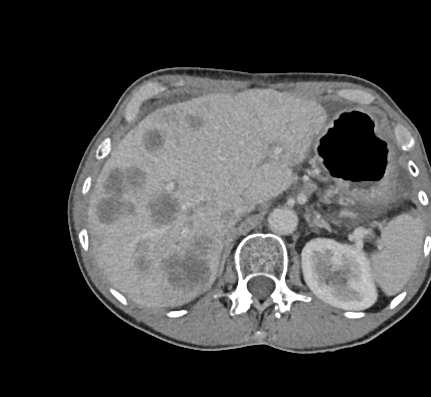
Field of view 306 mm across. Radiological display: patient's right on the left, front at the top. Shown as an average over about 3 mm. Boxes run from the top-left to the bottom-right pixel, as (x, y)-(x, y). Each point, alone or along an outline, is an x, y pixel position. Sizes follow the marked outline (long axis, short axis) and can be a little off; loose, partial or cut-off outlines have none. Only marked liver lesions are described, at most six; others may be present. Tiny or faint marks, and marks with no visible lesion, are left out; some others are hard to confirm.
CT of the liver with intravenous contrast, portal venous phase, transverse slice, soft-tissue window, W 350 L 50.
{"findings": "This slice shows six marked areas, which belong to two liver lesions. (1a) Poorly enhancing, hypoattenuating part, 45 x 35 mm, mainly in the right lobe, outline (202, 234) (207, 235) (213, 241) (213, 247) (209, 255) (211, 271) (209, 282) (203, 288) (193, 292) (184, 292) (172, 287) (159, 269) (160, 262) (171, 254) (181, 252) (195, 236). (2a) Lobulated poorly enhancing, hypoattenuating part in the right lobe, 47 x 30 mm overall, outline (132, 167) (140, 169) (145, 174) (145, 181) (142, 187) (131, 190) (124, 196) (127, 201) (133, 204) (134, 211) (130, 214) (122, 215) (112, 223) (101, 222) (96, 215) (95, 206) (104, 196) (103, 183) (108, 172) (114, 168) (127, 169). (2b) 25 x 24 mm poorly enhancing, hypoattenuating part in the right liver lobe, outline (162, 192) (171, 194) (177, 200) (179, 204) (179, 211) (171, 222) (163, 225) (156, 225) (152, 221) (150, 212) (147, 207) (147, 202) (152, 196). (2c) Hypoattenuating part, in the liver, at (194, 121). (2d) 19 x 16 mm hypoattenuating, poorly enhancing part in the right hepatic lobe, toward the front, outline (153, 128) (161, 128) (163, 130) (164, 142) (162, 146) (157, 150) (148, 151) (144, 146) (143, 136) (147, 130). (1b) Hypoattenuating part, 22 x 12 mm, in the right hepatic lobe, toward the back, outline (141, 242) (146, 246) (146, 253) (151, 261) (151, 268) (146, 272) (138, 270) (135, 266) (137, 245).", "appearance": "Part 1a is hypoattenuating to the liver parenchyma by about 35 HU (50 versus 85 HU).", "impression": "Multiple liver lesions. All are hypoattenuating to the liver."}